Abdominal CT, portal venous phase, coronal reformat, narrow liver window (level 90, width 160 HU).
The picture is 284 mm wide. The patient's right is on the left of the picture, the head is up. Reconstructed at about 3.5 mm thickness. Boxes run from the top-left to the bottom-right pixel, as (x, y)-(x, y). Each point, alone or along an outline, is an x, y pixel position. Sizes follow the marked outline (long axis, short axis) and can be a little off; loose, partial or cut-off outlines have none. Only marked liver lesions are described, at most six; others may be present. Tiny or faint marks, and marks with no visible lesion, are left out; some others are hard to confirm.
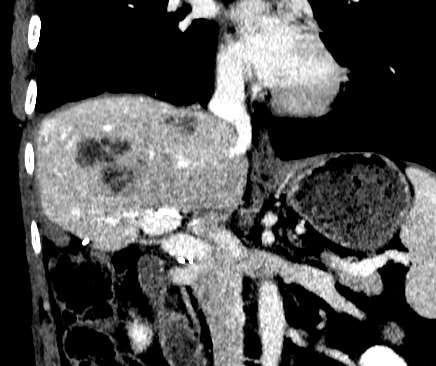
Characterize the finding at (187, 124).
Ovoid hypoattenuating lesion in the liver, about 1.9 x 1.2 cm. It measures about 75 HU against about 115 HU in the liver around it.
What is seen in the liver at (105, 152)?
Lobulated poorly enhancing, hypoattenuating lesion in the right lobe, about 4.3 x 3.0 cm overall. It is hypoattenuating to the liver parenchyma by about 55 HU (60 versus 115 HU). It may consist of adjoining lesions. It is well circumscribed.